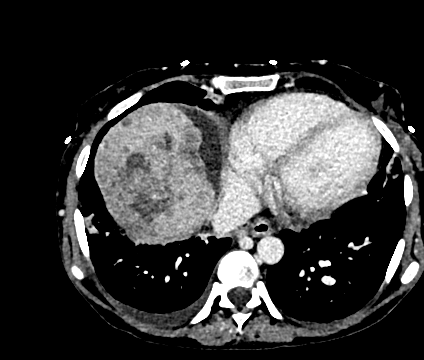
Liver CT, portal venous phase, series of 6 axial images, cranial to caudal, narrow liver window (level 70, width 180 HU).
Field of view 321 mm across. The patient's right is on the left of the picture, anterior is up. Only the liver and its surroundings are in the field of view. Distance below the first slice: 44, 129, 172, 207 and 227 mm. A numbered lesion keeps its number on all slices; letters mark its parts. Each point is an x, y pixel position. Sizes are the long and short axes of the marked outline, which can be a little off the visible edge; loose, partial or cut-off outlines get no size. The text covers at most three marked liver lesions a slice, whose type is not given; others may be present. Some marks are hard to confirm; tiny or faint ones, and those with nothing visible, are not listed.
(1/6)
At least two marked liver lesions are seen on this slice. (1) Large hypoattenuating mass, mostly in the right hepatic lobe, at (137, 197). (2) 7 mm hypoattenuating lesion in the right lobe, anteriorly, abutting the liver capsule, at (126, 122). Lesion 2 is too small to characterize. Lesion 1's attenuation is about 70 HU; the adjacent liver is about 95 HU. It enhances only in part, measuring from about 35 to 95 HU.
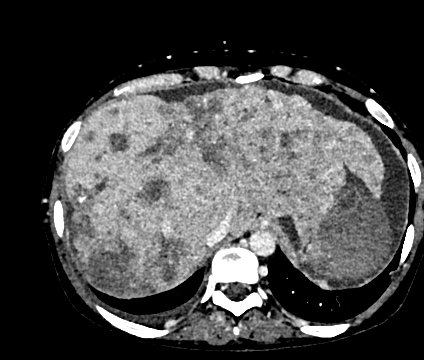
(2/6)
This slice shows at least ten marked areas, which belong to at least five liver lesions. (1a) Large faintly hypoattenuating part mostly in the left hepatic lobe, at (274, 156). (1b) Large poorly enhancing, hypoattenuating part, in the right liver lobe, subcapsular, at (119, 269). (1c) Hypoattenuating part, mostly in the right hepatic lobe, at (155, 191). Part 1a's attenuation is about 80 HU; the adjacent liver is about 95 HU. It enhances unevenly, from about 50 to 105 HU.
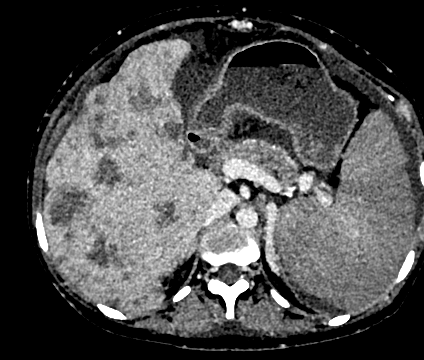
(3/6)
There are ten marked areas on this slice; they are parts of five liver lesions. (1a) Poorly enhancing, hypoattenuating part in the right lobe, at (69, 202). This slice passes near its lower end. (1b) Hypoattenuating part in the right hepatic lobe, posteriorly, at (103, 254). This slice passes near its lower end. (1c) Hypoattenuating part in the right liver lobe, at (101, 135). It is larger on the slices above. Part 1a measures about 50 HU against about 95 HU in the liver around it.
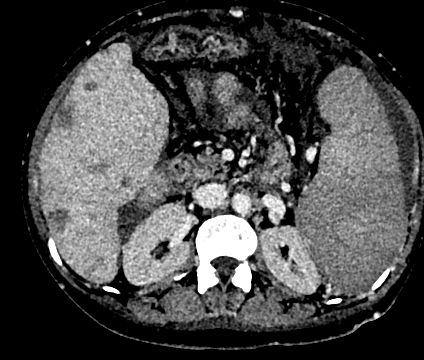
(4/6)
At least five marked liver lesions are seen on this slice. (3) Oval hypoattenuating, poorly enhancing focal lesion, 21 x 16 mm, in the right liver lobe, anteriorly, at (64, 118). (4) 18 x 16 mm rounded poorly enhancing, hypoattenuating focal lesion in the right hepatic lobe, at (59, 218). (5) Poorly enhancing, hypoattenuating focal lesion, 10 x 7 mm, in the right liver lobe, anteriorly, at (89, 86). Lesion 3's attenuation is about 50 HU; the adjacent liver is about 95 HU.
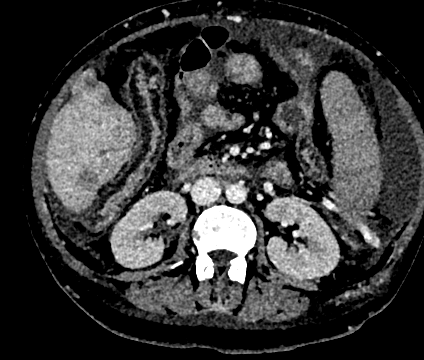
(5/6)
This slice shows three marked areas, which belong to two liver lesions. (6) 17 x 17 mm rounded hypoattenuating lesion in the right lobe, at (87, 178). (3a) Hypoattenuating, poorly enhancing part in the right liver lobe, toward the front, subcapsular, at (107, 100). It is larger on the slices above. (3b) Hypoattenuating part, in the right liver lobe, anteriorly, at (90, 83). This slice passes near its lower end. Lesion 6 is hypoattenuating to the liver parenchyma by about 35 HU (60 versus 95 HU).
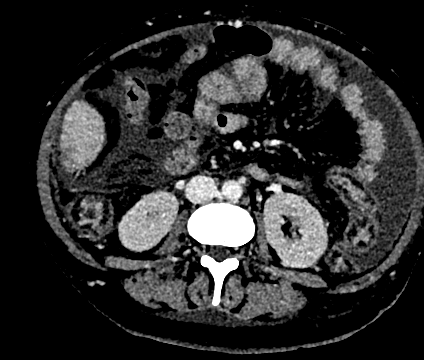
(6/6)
(7) Hypoattenuating lesion in the right liver lobe. Its attenuation is about 65 HU; the adjacent liver is about 90 HU. It lies at (69, 152).
IMPRESSION: More than 15 liver lesions are marked in the scan in both lobes.